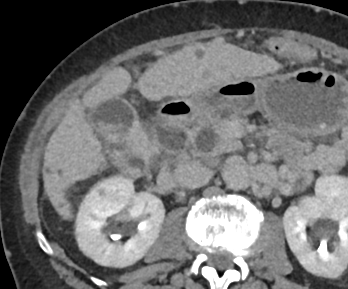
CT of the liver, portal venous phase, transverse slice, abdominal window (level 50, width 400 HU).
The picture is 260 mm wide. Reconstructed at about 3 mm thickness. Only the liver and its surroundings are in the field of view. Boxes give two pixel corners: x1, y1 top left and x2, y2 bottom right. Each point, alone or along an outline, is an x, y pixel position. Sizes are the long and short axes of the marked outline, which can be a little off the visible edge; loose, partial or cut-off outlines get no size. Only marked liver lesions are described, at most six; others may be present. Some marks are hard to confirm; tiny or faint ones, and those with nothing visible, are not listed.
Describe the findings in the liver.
This slice shows four marked liver lesions. (1) 0.8 cm hypoattenuating lesion in the left liver lobe, outline 197,49 203,51 203,55 200,58 198,58 195,54 195,51. (2) Hypoattenuating focal lesion, 0.5 cm, in the right liver lobe, within x1=57 y1=169 x2=62 y2=175. (3) 0.5 cm hypoattenuating lesion in the right lobe, within x1=45 y1=168 x2=51 y2=173. (4) 0.3 cm hypoattenuating lesion in the right hepatic lobe, toward the back, within x1=59 y1=204 x2=63 y2=207. At this size, all are too small to characterize.